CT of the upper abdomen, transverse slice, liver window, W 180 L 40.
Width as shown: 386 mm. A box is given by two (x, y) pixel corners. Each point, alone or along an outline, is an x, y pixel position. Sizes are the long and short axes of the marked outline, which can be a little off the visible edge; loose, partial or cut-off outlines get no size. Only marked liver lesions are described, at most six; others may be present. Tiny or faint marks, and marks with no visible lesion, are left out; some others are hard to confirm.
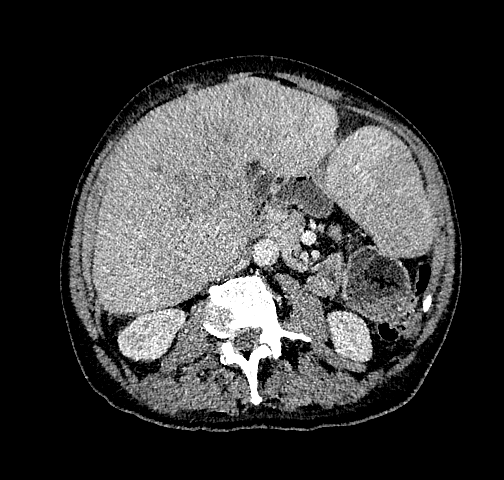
A faintly hypoattenuating lesion is seen in the left lobe; it measures about 12 by 10 mm on this slice. It measures about 50 HU against about 65 HU in the liver around it. It lies within (235, 84)-(250, 96).